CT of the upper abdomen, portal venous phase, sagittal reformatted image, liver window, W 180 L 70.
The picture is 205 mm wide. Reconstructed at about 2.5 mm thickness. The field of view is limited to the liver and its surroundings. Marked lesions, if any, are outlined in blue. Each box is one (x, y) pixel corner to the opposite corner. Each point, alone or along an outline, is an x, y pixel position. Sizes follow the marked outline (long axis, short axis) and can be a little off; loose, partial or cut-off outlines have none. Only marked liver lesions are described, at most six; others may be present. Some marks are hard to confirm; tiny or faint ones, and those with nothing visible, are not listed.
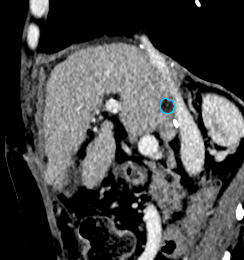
Description: This plane shows a round hypoattenuating focal lesion in the liver, about 12 by 11 mm. Its attenuation is about 10 HU; the adjacent liver is about 90 HU. Its margin is well defined.
Summary: Round hypoattenuating focal lesion in the liver, 1.2 cm on this plane.